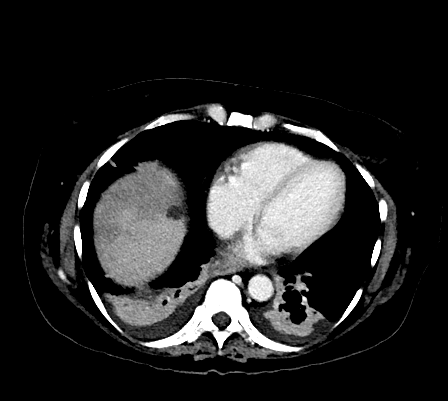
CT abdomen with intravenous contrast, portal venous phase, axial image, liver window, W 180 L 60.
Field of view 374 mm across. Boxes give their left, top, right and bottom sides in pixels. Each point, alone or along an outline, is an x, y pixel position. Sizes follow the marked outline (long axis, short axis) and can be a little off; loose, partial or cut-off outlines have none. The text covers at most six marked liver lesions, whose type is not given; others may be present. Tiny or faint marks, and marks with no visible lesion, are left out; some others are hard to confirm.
There is a round hypoattenuating lesion in the liver, measuring about 1.4 x 1.2 cm. It measures about 5 HU against about 70 HU in the liver around it. Position: left=166, top=205, right=182, bottom=219.